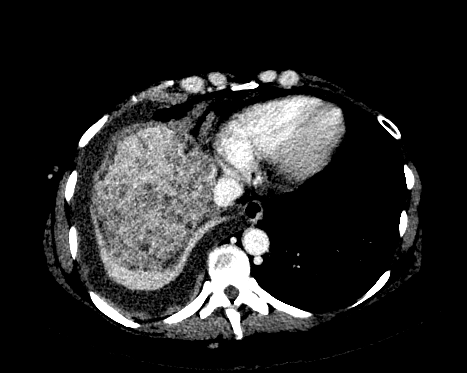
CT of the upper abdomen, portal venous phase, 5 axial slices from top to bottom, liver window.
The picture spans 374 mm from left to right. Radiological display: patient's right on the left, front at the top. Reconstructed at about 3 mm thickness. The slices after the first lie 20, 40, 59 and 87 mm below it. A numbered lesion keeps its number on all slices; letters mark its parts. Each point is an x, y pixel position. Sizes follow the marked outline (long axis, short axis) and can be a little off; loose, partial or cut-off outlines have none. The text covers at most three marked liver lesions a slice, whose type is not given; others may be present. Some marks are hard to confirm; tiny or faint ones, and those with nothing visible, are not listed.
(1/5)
One marked liver lesion appears as at least two separate parts on this slice. (1a) Large faintly hypoattenuating part, mostly in the right hepatic lobe, at (182, 195). (1b) Hypoattenuating part, in the right hepatic lobe, at (123, 191). Part 1a measures about 95 HU against about 110 HU in the liver around it. Its outline is notched, as when neighboring lesions touch.
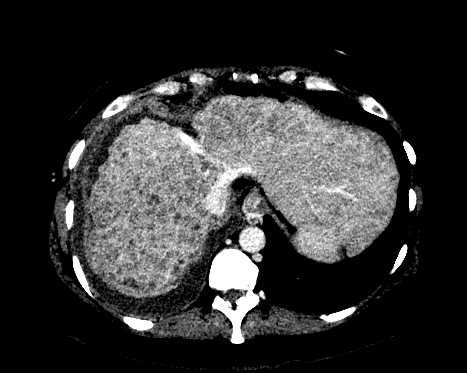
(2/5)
At least three marked liver lesions are seen on this slice. (1) Large heterogeneously enhancing mass mostly in the right hepatic lobe, at (149, 251). (2) Slightly hypoattenuating lesion, in the left lobe, at (221, 113). (3) Hypoattenuating lesion, in the liver, at (148, 164). It is larger on the slices below.
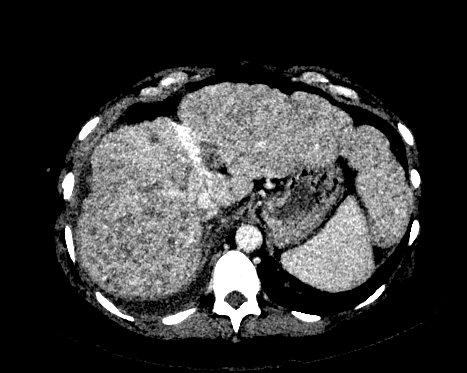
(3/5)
This slice shows at least two marked liver lesions. (1) Large heterogeneously enhancing mass mainly in the right lobe, at (130, 266). (4) Hypoattenuating focal lesion, 8 mm, in the liver, at (153, 138). At this size, lesion 4 is too small to characterize. Lesion 1 could be a cluster of lesions or two adjacent lesions that have merged.
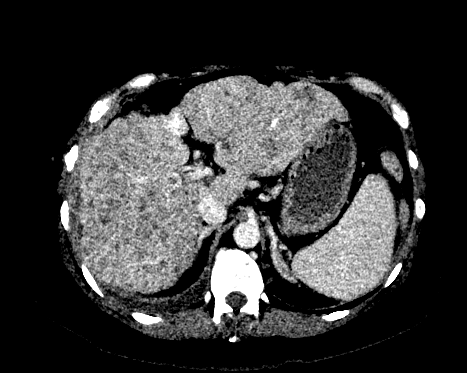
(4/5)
This slice shows at least two marked liver lesions. (5) Oval hypoattenuating lesion, 13 x 10 mm, in the left lobe, at (270, 146). (6) Hypoattenuating focal lesion, in the left liver lobe, at (300, 92). Lesion 5 is hypoattenuating to the liver parenchyma by about 25 HU (85 versus 110 HU).
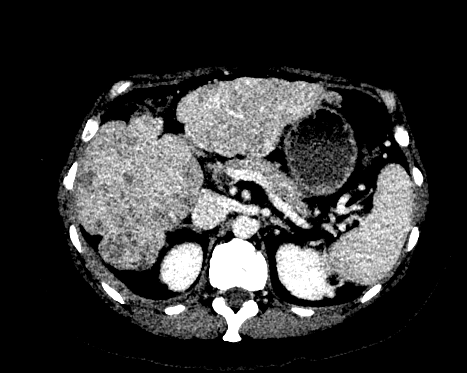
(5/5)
There are at least four marked areas on this slice; they are parts of at least three liver lesions. (1a) Part in the right lobe, at (104, 200). This slice passes near its lower end. (1b) Hypoattenuating part in the right lobe, at (114, 248). It is larger on the slices above. (7) Hypoattenuating lesion, in the right liver lobe, at (161, 215).
IMPRESSION: More than 15 liver lesions are marked in the scan in both lobes.